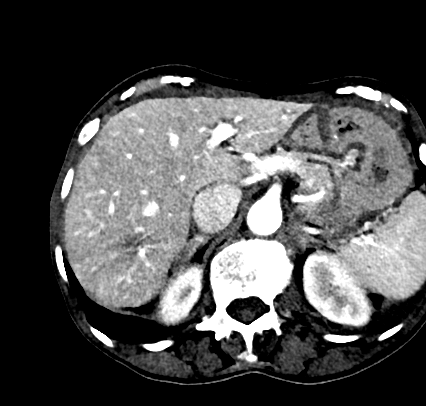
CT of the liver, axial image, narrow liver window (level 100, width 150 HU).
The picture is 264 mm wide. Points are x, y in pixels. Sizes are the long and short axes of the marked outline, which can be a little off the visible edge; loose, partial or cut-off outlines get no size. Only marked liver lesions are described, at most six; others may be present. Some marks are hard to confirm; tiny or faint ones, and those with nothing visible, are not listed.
FINDINGS: Hypoattenuating lesion in the right lobe. It is larger on the slices above. It measures about 85 HU against about 115 HU in the liver around it. It lies at (131, 244).
Impression: Hypoattenuating lesion in the right lobe on this slice.